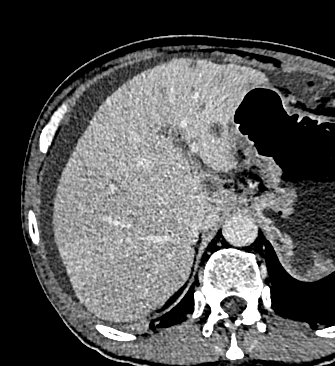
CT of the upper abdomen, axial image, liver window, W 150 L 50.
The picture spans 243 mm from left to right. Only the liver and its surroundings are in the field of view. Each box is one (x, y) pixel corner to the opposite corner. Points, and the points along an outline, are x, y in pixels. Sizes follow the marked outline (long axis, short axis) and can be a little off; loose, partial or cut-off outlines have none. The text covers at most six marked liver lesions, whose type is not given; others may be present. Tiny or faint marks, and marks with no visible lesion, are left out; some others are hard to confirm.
Findings: This slice shows at least three marked liver lesions. (1) 13 x 11 mm round hypoattenuating focal lesion in the liver, within (201, 178) to (217, 193). (2) Round hypoattenuating focal lesion, 11 x 10 mm, in the left lobe, within (209, 123) to (222, 136). (3) 7 mm hypoattenuating lesion in the left lobe, within (189, 60) to (197, 67). At this size, lesion 3 is too small to characterize. Lesion 1 is hypoattenuating to the liver parenchyma by about 35 HU (35 versus 70 HU).
Summary: Multiple liver lesions, up to 1.3 cm here. All are hypoattenuating to the liver.